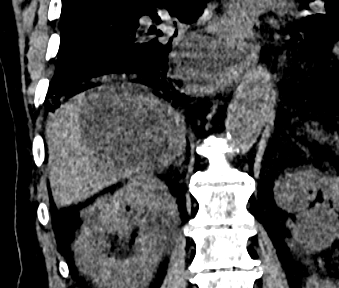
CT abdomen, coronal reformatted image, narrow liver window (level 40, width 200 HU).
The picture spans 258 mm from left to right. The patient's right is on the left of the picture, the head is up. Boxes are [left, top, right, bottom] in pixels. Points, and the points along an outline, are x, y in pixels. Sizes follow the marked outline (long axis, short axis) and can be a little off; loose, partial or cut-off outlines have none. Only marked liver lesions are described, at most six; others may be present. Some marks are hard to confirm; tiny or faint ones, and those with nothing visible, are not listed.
A focal lesion is seen in the right liver lobe, subcapsular; it measures about 76 by 67 mm on this plane. Its outline runs through 115,76 122,76 126,78 129,83 144,88 149,93 151,99 159,101 173,118 176,126 174,135 167,152 156,164 135,170 113,171 97,164 89,156 82,144 79,128 82,103 89,91 106,86.